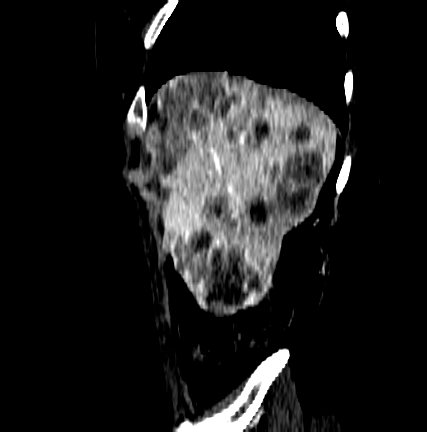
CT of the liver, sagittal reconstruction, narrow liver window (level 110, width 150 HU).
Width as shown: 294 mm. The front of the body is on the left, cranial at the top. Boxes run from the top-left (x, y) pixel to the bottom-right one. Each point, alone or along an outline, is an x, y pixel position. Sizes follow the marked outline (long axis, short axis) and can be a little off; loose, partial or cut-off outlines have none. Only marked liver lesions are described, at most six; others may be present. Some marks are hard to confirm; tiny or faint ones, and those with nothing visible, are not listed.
There are eight marked areas on this plane; they are parts of six liver lesions. (1a) Lobulated hypoattenuating part in the right hepatic lobe, subcapsular, 80 x 47 mm overall, outline 193,74 196,79 199,74 219,74 226,87 238,92 239,104 235,104 226,117 210,117 205,130 192,135 189,152 182,153 172,174 158,174 146,140 153,126 159,92 173,79 192,79. (1b) Lobulated hypoattenuating part in the right lobe, 62 x 41 mm overall, within (178, 227) to (261, 309). (2) Large hypoattenuating lesion, in the right liver lobe, at (295, 188). (3) 22 x 20 mm rounded hypoattenuating lesion in the right hepatic lobe, within (203, 196) to (230, 222). (4) Hypoattenuating focal lesion, in the right hepatic lobe, at (259, 131). (5) 16 x 13 mm hypoattenuating lesion in the right liver lobe, posteriorly, within (291, 122) to (309, 143). Part 1a is hypoattenuating to the liver parenchyma by about 40 HU (85 versus 125 HU). Its attenuation is heterogeneous, from about 60 to 110 HU. It may consist of adjoining lesions.